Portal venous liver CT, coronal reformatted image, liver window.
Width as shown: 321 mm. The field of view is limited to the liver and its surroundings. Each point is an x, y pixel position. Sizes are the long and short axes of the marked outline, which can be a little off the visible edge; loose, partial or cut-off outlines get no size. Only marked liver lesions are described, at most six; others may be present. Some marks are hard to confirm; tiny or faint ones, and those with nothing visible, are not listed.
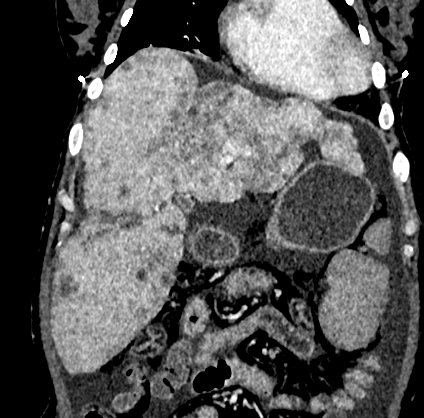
- Findings: This plane shows at least ten marked areas, which belong to at least five liver lesions. (1a) Large hypoattenuating part, mainly in the left lobe, at (207, 106). (1b) Lobulated poorly enhancing, hypoattenuating part mostly in the right hepatic lobe, at (127, 218). (1c) Hypoattenuating part, in the left hepatic lobe, at (318, 135). (2) 1.9 x 1.8 cm poorly enhancing, hypoattenuating lesion in the right liver lobe, at (65, 286). (3a) Hypoattenuating part in the liver, at (154, 258). (3b) Rounded hypoattenuating part, 1.1 x 1.0 cm, in the liver, at (142, 274).
- Appearance: Part 1a is hypoattenuating to the liver parenchyma by about 20 HU (80 versus 100 HU). Its outline is notched, as when neighboring lesions touch.
- Impression: Multiple liver lesions in both lobes. All are hypoattenuating to the liver.